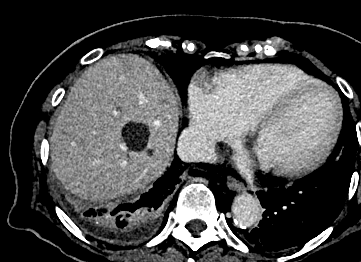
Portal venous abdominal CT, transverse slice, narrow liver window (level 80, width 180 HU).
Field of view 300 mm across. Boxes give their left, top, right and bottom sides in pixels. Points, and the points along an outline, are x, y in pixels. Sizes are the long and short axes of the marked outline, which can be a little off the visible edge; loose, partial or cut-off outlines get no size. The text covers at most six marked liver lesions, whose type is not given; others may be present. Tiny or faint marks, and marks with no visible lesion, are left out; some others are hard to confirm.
Two focal liver lesions are marked on this slice. (1) 25 x 22 mm rounded hypoattenuating focal lesion in the liver, within left=122, top=122, right=148, bottom=150. (2) 4 mm hypoattenuating focal lesion in the liver, within left=148, top=150, right=152, bottom=154. At this size, lesion 2 is too small to characterize. Lesion 1 measures about 15 HU against about 90 HU in the liver around it. It is well circumscribed.